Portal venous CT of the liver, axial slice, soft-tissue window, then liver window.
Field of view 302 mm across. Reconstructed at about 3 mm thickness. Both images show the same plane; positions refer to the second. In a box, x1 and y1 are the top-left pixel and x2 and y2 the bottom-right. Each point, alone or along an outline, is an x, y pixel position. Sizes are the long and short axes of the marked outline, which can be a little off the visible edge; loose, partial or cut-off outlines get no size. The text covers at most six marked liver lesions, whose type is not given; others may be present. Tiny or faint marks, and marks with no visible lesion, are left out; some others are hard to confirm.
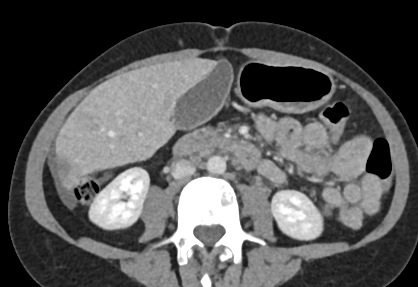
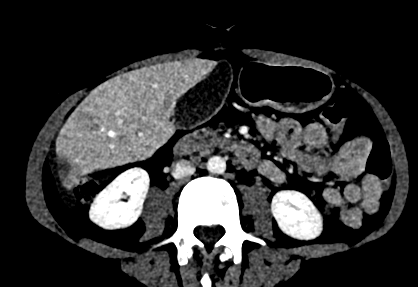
Description: Poorly enhancing, hypoattenuating lesion in the right hepatic lobe, about 1.1 x 0.9 cm. It is hypoattenuating to the liver parenchyma by about 50 HU (45 versus 95 HU). Its edge follows 62,159 67,160 71,166 66,173 62,173 59,168 59,163.
Impression: Poorly enhancing, hypoattenuating lesion in the right hepatic lobe, 1.1 cm on this slice.